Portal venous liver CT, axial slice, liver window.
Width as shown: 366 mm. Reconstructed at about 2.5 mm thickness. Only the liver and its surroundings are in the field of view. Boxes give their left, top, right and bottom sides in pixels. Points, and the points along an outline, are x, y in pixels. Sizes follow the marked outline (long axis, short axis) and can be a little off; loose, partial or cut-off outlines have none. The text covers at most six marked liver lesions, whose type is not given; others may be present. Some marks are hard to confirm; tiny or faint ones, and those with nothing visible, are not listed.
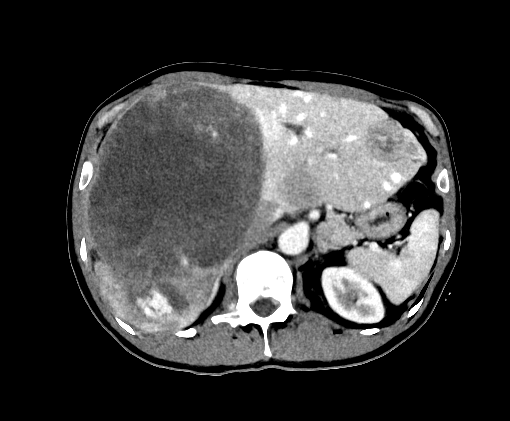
- Findings: This slice shows at least three marked liver lesions. (1) 173 by 132 mm ovoid poorly enhancing, hypoattenuating mass in the liver, outline (182, 82) (224, 94) (251, 112) (264, 164) (261, 202) (272, 204) (273, 210) (266, 213) (260, 207) (238, 250) (222, 263) (219, 280) (203, 305) (183, 319) (166, 321) (134, 307) (113, 281) (108, 260) (99, 252) (93, 236) (90, 187) (100, 148) (120, 120) (162, 87). (2) 40 by 29 mm oval hypoattenuating lesion in the left liver lobe, outline (385, 120) (390, 120) (397, 124) (392, 130) (393, 132) (397, 128) (401, 127) (415, 142) (417, 145) (417, 150) (413, 155) (399, 155) (388, 159) (382, 159) (375, 156) (367, 149) (364, 142) (364, 136) (367, 129) (370, 126). (3) 29 by 27 mm round hypoattenuating lesion mainly in the left lobe, outline (299, 167) (305, 168) (309, 173) (314, 181) (317, 191) (317, 195) (313, 201) (300, 206) (290, 203) (280, 193) (280, 185) (284, 178) (293, 170).
- Appearance: Lesion 1's attenuation is about 40 HU; the adjacent liver is about 85 HU.
- Impression: Multiple liver lesions in both lobes, up to 17.3 cm here. All are hypoattenuating to the liver.